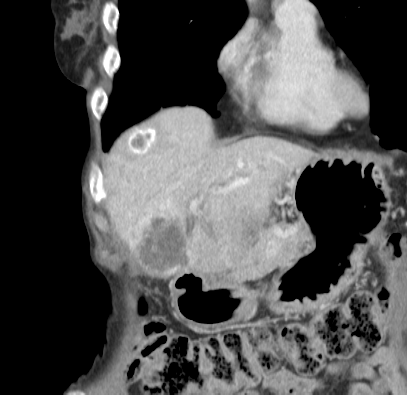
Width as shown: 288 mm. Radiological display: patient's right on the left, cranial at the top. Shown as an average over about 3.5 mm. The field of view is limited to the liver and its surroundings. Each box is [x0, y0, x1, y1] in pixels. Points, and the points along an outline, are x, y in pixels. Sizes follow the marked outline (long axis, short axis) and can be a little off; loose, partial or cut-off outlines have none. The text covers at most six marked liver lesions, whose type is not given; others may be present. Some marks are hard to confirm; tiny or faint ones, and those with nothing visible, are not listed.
CT of the upper abdomen with intravenous contrast, portal venous phase, coronal reformatted image, soft-tissue window, W 400 L 40.
Description: This plane shows three marked liver lesions. (1) 41 by 38 mm rounded hypoattenuating mass mostly in the right hepatic lobe, outline 154,218 175,219 185,229 187,233 185,251 188,262 182,268 169,268 166,271 154,272 150,271 140,261 136,248 143,232 150,225 152,219. (2) Heterogeneous lesion, 24 by 19 mm, in the right hepatic lobe, outline 136,129 155,129 155,140 152,141 153,146 150,147 146,155 137,155 136,152 129,152 127,149 129,134 135,132. (3) Hypoattenuating lesion in the liver, at (250, 231). Lesion 1 is hypoattenuating to the liver parenchyma by about 80 HU (50 versus 130 HU). It enhances only in part, measuring from about 30 to 85 HU.
Conclusion: Three liver lesions, the largest 4.1 cm on this plane.